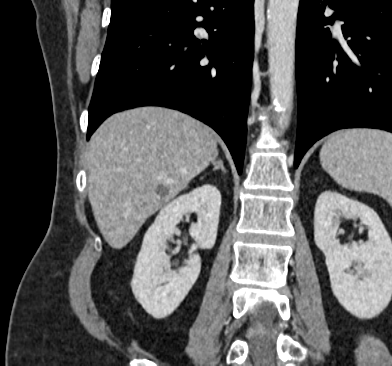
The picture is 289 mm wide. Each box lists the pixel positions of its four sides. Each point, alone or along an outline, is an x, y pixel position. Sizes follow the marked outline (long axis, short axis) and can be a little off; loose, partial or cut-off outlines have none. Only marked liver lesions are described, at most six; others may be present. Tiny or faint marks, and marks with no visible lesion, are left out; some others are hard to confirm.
Portal venous liver CT, coronal reformatted image, soft-tissue window, W 400 L 50.
Description: Two focal liver lesions are marked on this plane. (1) 1.1 x 0.9 cm hypoattenuating lesion in the right lobe, outline (158, 184) (163, 184) (168, 188) (167, 195) (164, 195) (162, 197) (161, 195) (156, 193) (155, 188). (2) Hypoattenuating lesion, in the right lobe, at (180, 120). Lesion 1 measures about 25 HU against about 95 HU in the liver around it. It is well defined.
Conclusion: Two liver lesions in the right lobe, the largest 1.1 cm on this plane.